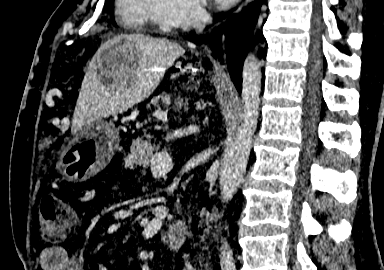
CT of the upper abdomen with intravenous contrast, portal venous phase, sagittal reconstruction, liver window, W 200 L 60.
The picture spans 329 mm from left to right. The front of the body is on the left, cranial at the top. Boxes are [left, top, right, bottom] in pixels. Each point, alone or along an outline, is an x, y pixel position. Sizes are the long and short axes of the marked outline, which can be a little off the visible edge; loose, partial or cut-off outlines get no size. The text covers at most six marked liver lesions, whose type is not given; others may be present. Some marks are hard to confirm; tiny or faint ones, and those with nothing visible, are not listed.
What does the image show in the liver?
There is an ovoid poorly enhancing, hypoattenuating mass in the left lobe, measuring about 47 by 36 mm.
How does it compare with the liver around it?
Its attenuation is about 55 HU; the adjacent liver is about 85 HU.
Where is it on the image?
It lies within [97, 37, 140, 91].